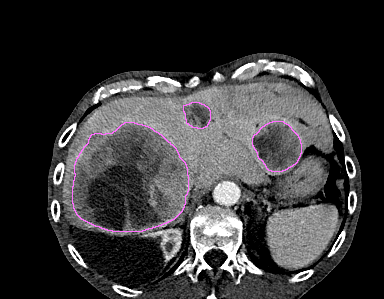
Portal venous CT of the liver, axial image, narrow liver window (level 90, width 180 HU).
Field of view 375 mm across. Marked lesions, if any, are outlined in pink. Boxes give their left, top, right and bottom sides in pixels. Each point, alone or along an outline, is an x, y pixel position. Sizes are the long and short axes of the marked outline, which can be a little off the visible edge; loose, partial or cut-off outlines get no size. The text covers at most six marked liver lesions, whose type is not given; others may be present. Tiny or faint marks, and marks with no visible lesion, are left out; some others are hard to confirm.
On this image: Three focal liver lesions are marked on this slice. (1) Hypoattenuating mass lesion, 116 x 104 mm, mostly in the right hepatic lobe, at (131, 180). (2) Round poorly enhancing, hypoattenuating mass lesion, 48 x 48 mm, in the left lobe, at (278, 146). (3) 28 x 23 mm hypoattenuating lesion in the left hepatic lobe, at (197, 115). Lesion 1's attenuation is about 55 HU; the adjacent liver is about 100 HU. It is partially enhancing, ranging from about 15 to 90 HU.
Conclusion: Multiple liver lesions in both lobes, up to 11.6 cm here. All are hypoattenuating to the liver.